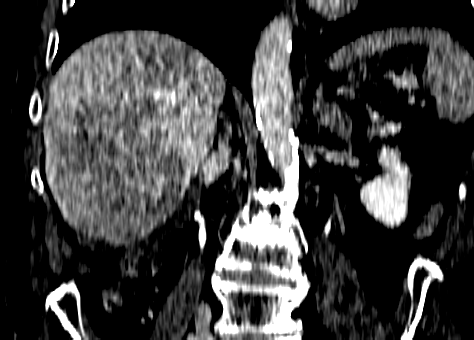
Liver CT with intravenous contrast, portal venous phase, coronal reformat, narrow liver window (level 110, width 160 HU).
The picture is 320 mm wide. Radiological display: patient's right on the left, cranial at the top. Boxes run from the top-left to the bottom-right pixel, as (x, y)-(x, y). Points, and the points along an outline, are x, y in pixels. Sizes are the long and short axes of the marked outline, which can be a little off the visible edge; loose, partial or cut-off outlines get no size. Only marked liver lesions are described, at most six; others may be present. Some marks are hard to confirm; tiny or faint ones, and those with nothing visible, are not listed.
{"findings": "There is a large hypoattenuating lesion in the right lobe.", "appearance": "Its attenuation is about 90 HU; the adjacent liver is about 125 HU. It enhances unevenly, from about 55 to 120 HU.", "position": "(116, 190).", "impression": "Large hypoattenuating lesion in the right lobe on this plane."}